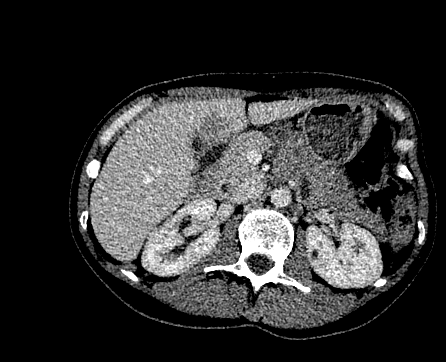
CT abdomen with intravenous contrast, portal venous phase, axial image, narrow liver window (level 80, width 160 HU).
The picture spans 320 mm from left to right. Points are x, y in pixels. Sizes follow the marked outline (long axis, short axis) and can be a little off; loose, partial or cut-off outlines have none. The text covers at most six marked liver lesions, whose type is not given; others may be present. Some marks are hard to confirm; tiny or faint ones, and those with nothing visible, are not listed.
Findings: Hypoattenuating lesion in the liver, about 2.6 x 2.0 cm. It is hypoattenuating to the liver parenchyma by about 20 HU (75 versus 95 HU).
IMPRESSION: Hypoattenuating lesion in the liver, 2.6 cm on this slice.